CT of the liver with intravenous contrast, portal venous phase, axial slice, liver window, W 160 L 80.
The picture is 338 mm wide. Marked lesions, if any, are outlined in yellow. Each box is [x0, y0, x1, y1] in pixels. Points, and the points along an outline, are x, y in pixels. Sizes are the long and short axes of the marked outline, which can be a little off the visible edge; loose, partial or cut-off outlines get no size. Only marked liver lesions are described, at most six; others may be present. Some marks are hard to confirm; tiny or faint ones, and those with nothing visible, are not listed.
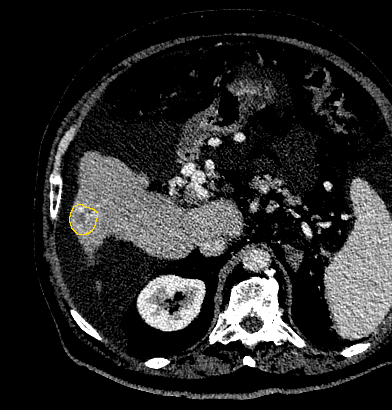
- Findings: Nearly isoattenuating lesion in the right lobe, about 25 x 24 mm.
- Appearance: It measures about 90 HU against about 85 HU in the liver around it.
- Impression: Nearly isoattenuating lesion in the right lobe, up to 2.5 cm here.